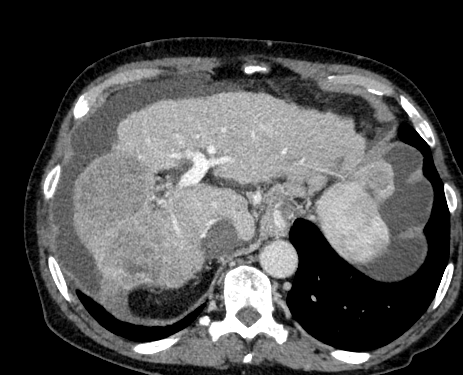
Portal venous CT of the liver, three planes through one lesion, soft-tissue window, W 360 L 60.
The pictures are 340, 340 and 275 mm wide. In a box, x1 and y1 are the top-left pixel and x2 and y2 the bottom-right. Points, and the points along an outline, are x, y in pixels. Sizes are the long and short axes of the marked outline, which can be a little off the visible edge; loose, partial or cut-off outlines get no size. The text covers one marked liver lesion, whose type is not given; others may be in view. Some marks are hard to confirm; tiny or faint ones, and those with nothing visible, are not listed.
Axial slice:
There is a hypoattenuating mass lesion in the right liver lobe, measuring about 59 x 49 mm. It measures about 85 HU against about 110 HU in the liver around it. Location on the image: x1=76 y1=155 x2=146 y2=226.
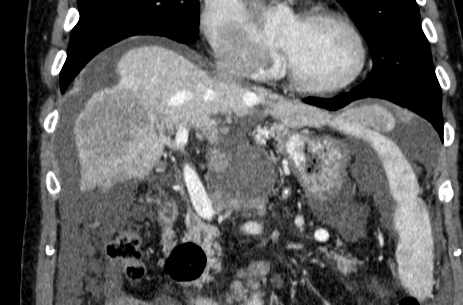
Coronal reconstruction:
62 x 46 mm. It lies within x1=77 y1=89 x2=148 y2=164.
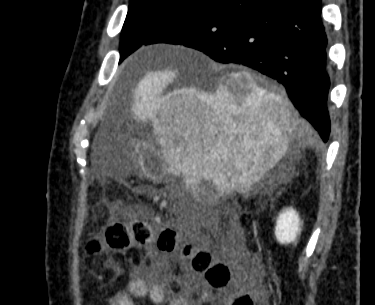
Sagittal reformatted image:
53 x 51 mm. It lies within x1=156 y1=90 x2=226 y2=160.
Conclusion: The lesion is 5.4 x 5.4 x 5.7 cm in extent (transverse x anteroposterior x craniocaudal), about 72 mL.